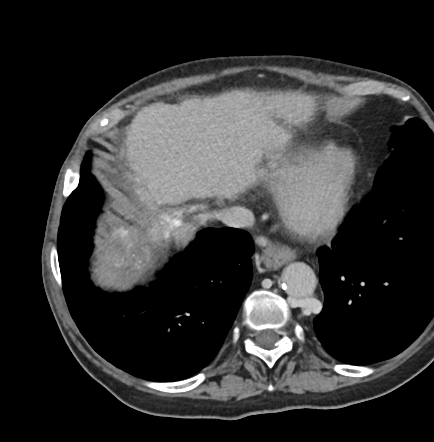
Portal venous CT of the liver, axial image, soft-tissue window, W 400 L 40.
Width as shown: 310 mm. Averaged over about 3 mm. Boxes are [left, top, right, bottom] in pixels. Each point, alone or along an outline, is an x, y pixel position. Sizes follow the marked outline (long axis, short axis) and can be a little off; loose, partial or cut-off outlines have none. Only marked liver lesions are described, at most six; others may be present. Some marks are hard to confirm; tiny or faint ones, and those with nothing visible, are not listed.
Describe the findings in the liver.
This slice shows a hypoattenuating, poorly enhancing lesion in the right lobe.
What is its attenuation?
Its attenuation is about 55 HU; the adjacent liver is about 95 HU.
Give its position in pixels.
Location on the image: (130, 249).